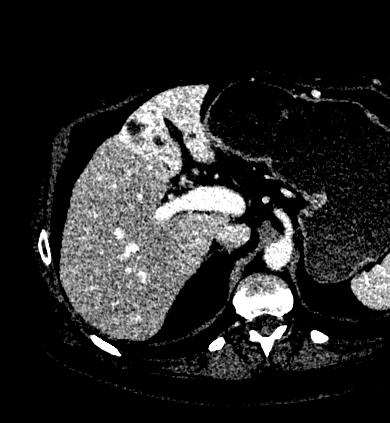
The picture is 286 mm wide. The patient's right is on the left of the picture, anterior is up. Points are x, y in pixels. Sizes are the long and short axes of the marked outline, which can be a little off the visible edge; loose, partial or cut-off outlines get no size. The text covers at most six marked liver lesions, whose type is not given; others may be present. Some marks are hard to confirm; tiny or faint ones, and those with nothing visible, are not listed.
CT abdomen, portal venous phase, transverse slice, narrow liver window (level 100, width 150 HU).
{"findings": "One marked liver lesion appears as two separate parts on this slice. (1a) Hypoattenuating part, in the right lobe, toward the front, at (135, 129). This slice passes near its upper end. (1b) Hypoattenuating part, in the liver, at (157, 140). This slice passes near its upper end."}